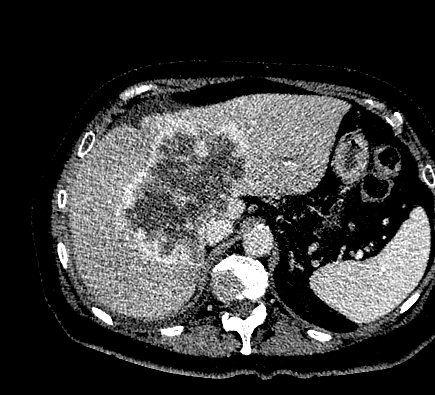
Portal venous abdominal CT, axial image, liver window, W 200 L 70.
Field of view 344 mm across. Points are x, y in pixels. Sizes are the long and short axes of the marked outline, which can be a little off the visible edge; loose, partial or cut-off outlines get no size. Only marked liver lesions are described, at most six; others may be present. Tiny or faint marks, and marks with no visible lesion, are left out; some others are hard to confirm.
Findings: Large hypoattenuating lesion in the liver. Its attenuation is about 50 HU; the adjacent liver is about 95 HU. It enhances only in part, measuring from about 10 to 120 HU. Location on the image: (189, 178).
Conclusion: Large hypoattenuating lesion in the liver on this slice.